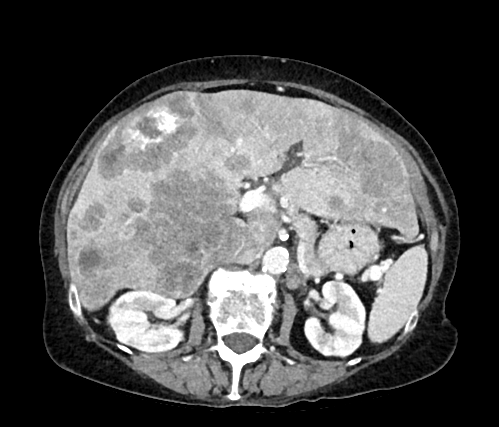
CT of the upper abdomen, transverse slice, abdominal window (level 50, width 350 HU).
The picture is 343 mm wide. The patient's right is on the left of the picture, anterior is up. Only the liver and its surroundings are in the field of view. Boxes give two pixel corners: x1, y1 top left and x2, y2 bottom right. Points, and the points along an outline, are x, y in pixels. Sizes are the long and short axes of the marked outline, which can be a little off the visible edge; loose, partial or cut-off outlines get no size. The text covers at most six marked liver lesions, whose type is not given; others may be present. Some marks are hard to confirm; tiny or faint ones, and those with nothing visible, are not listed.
- Findings: There are nine marked areas on this slice; they are parts of three liver lesions. (1a) 91 x 84 mm hypoattenuating part in the liver, outline 174,170 185,171 193,177 202,177 208,171 217,176 231,194 232,215 244,229 245,236 234,254 205,268 193,291 165,295 158,290 158,270 147,253 130,243 130,221 124,216 129,212 129,201 148,203 153,184. (1b) 80 x 42 mm ovoid heterogeneous part in the liver, outline 174,94 186,95 190,100 195,112 194,122 197,130 188,141 186,146 176,153 168,164 157,170 151,171 127,169 114,177 104,177 98,168 98,158 117,126 123,120 136,115 144,109 149,108 153,103. (1c) Large hypoattenuating part, in the left hepatic lobe, at (378, 173). (2) Lobulated hypoattenuating mass in the right hepatic lobe, toward the back, 38 x 26 mm overall, outline 88,247 96,248 114,259 114,263 101,272 101,274 107,279 108,293 103,299 97,301 89,301 81,289 85,279 79,269 77,261 80,252. (3) Ovoid hypoattenuating focal lesion, 22 x 14 mm, in the right hepatic lobe, outline 95,203 101,204 104,207 104,216 97,229 89,231 84,230 80,226 80,220 89,206. (1d) Ovoid hypoattenuating part, 17 x 12 mm, in the left liver lobe, outline 233,154 246,157 249,162 247,167 239,171 230,169 225,164 225,160 227,157.
- Appearance: Part 1a is hypoattenuating to the liver parenchyma by about 50 HU (85 versus 135 HU). Its attenuation is heterogeneous, from about 60 to 120 HU.
- Impression: Multiple liver lesions in both lobes.